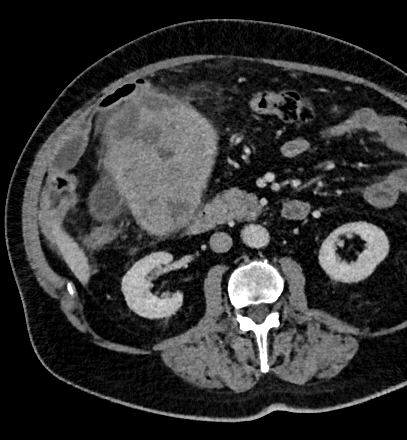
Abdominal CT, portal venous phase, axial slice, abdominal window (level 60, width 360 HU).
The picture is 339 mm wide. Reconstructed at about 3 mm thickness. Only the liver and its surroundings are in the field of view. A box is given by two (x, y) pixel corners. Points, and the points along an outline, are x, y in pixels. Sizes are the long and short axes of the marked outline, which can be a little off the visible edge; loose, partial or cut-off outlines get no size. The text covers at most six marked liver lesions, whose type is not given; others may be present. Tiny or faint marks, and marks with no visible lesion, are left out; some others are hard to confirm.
Findings: Oval mass lesion in the liver, about 124 by 90 mm. It enhances only in part, measuring from about 20 to 85 HU. Location on the image: (108, 91)-(217, 238).
Summary: Oval mass lesion in the liver, 12.4 cm on this slice.